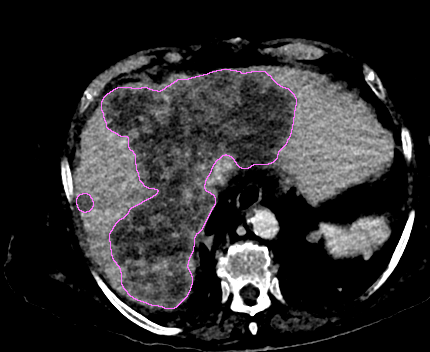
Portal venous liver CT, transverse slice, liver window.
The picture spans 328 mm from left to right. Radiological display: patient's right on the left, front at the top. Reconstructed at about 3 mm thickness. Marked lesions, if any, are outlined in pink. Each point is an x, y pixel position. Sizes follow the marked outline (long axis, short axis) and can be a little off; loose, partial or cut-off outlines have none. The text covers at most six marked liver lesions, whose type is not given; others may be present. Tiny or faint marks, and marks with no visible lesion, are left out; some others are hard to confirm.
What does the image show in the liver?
This slice shows two marked areas that join into one lesion outside it. (1a) Hypoattenuating part in the liver, 198 x 117 mm overall, at (177, 134). (1b) 14 x 12 mm rounded hypoattenuating part in the right lobe, at (84, 202).
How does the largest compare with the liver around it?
Part 1a measures about 55 HU against about 105 HU in the liver around it. It is partially enhancing, ranging from about 30 to 85 HU. Its outline is notched, as when neighboring lesions touch.